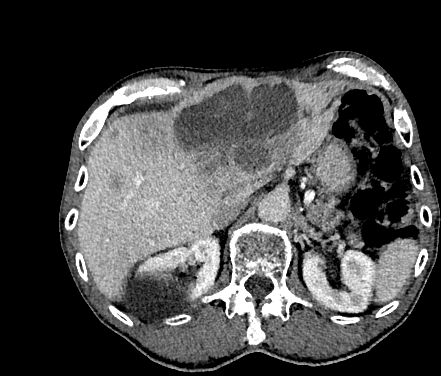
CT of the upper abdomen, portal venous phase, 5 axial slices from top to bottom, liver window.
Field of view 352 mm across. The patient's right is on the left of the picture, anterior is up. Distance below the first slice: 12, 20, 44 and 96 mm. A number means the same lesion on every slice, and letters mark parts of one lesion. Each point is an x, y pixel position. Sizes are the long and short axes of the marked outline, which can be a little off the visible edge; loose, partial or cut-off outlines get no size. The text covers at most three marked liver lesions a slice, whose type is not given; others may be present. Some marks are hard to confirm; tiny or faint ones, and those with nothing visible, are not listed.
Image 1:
This slice shows at least three marked liver lesions. (1) Large poorly enhancing, hypoattenuating lesion mostly in the left hepatic lobe, at (235, 131). (2) 1.6 x 1.2 cm hypoattenuating lesion in the right liver lobe, at (116, 181). (3) Hypoattenuating lesion, 0.7 cm, in the right lobe, toward the front, at (114, 133). At this size, lesion 3 is too small to characterize. Lesion 1 is hypoattenuating to the liver parenchyma by about 45 HU (40 versus 85 HU).
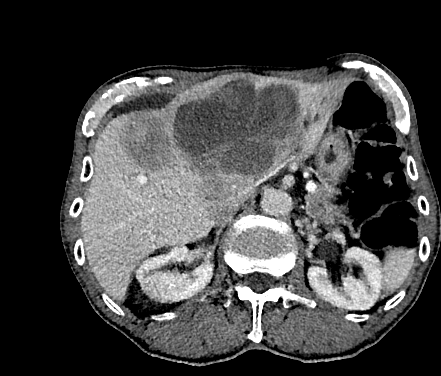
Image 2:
(1) A hypoattenuating, poorly enhancing mass lesion is seen in the liver; it measures about 14.6 x 8.6 cm overall on this slice. Its attenuation is about 45 HU; the adjacent liver is about 90 HU. Its outline is notched, as when neighboring lesions touch.
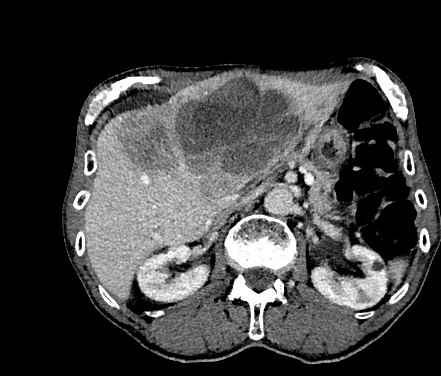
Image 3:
(1) There is a lobulated hypoattenuating, poorly enhancing lesion in the liver, measuring about 15.0 x 9.1 cm overall. It is hypoattenuating to the liver parenchyma by about 40 HU (50 versus 90 HU). It may consist of adjoining lesions.
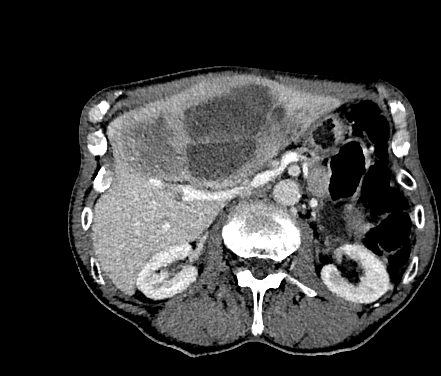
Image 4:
(1) A poorly enhancing, hypoattenuating mass lesion is seen in the liver; it measures about 13.3 x 6.5 cm overall on this slice. It measures about 45 HU against about 85 HU in the liver around it. It could be a cluster of lesions or two adjacent lesions that have merged.
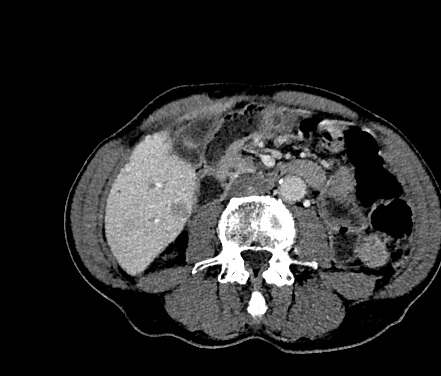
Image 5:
(4) Rounded hypoattenuating focal lesion in the right lobe, about 1.5 x 1.2 cm. It measures about 75 HU against about 100 HU in the liver around it.
Summary: These slices show four marked liver lesions in both lobes.